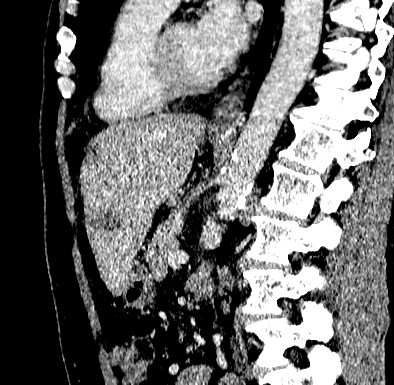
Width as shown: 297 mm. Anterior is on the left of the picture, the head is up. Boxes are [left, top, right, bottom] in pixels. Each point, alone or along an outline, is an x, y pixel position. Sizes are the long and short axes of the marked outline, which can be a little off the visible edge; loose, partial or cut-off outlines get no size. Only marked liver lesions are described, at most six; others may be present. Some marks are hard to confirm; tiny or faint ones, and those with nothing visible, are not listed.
CT of the upper abdomen, sagittal reformat, narrow liver window (level 60, width 160 HU).
Two focal liver lesions are marked on this plane. (1) Oval hypoattenuating lesion, in the left hepatic lobe, at (109, 221). This plane passes near its edge. (2) 13 by 11 mm hypoattenuating lesion in the left hepatic lobe, subcapsular, outline 89,143 97,143 98,145 98,154 95,158 87,157 86,147. Lesion 1 is hypoattenuating to the liver parenchyma by about 35 HU (45 versus 80 HU).